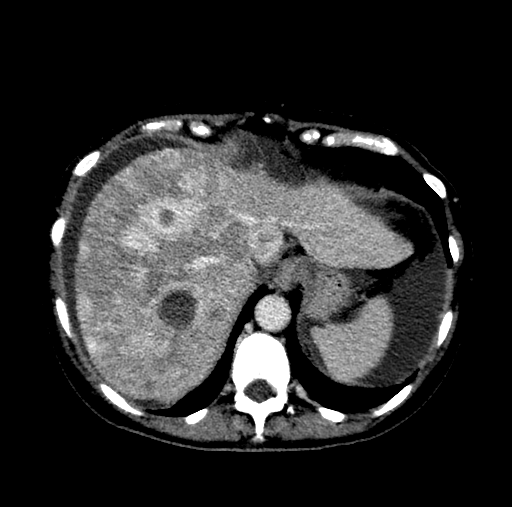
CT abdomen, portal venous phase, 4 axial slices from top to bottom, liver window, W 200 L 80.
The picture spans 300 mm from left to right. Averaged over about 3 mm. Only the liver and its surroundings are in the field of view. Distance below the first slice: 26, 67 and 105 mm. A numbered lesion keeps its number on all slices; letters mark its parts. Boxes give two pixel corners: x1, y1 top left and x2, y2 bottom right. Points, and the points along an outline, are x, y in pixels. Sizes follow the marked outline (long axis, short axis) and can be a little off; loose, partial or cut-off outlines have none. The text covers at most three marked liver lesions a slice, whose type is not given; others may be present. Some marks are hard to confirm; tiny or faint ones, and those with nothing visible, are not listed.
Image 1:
This slice shows at least five marked liver lesions. (1) Faintly hypoattenuating mass lesion, in the liver, at (158, 178). (2) Rounded hypoattenuating focal lesion, 24 x 24 mm, mainly in the right lobe, within x1=157 y1=290 x2=196 y2=330. (3) Hypoattenuating focal lesion, in the liver, at (163, 217). Lesion 1 measures about 85 HU against about 95 HU in the liver around it. Its outline is notched, as when neighboring lesions touch.
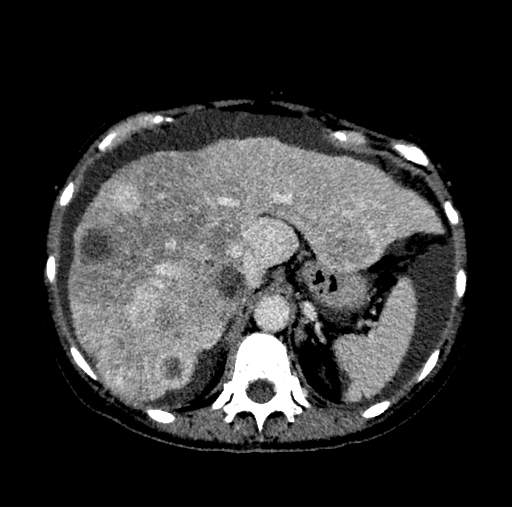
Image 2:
At least five marked liver lesions are seen on this slice. (4) Hypoattenuating lesion, in the right liver lobe, at (97, 247). (5) Faintly hypoattenuating lesion, in the liver, at (347, 251). (6) Poorly enhancing, hypoattenuating lesion, 22 x 19 mm, in the liver, within x1=212 y1=262 x2=245 y2=299.
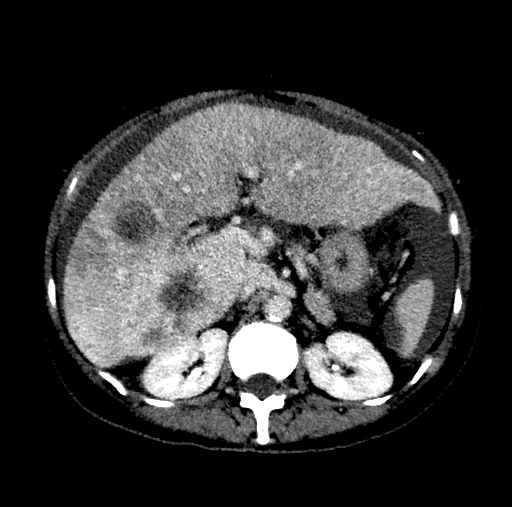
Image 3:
This slice shows at least two marked liver lesions. (7) Hypoattenuating lesion, 53 x 26 mm overall, mostly in the right hepatic lobe, outline 184,268 193,268 199,275 201,286 205,294 205,301 200,308 189,313 185,317 183,329 174,335 169,345 164,347 149,346 143,341 144,334 156,325 169,325 172,322 171,315 158,300 160,289 170,274. (8) 28 x 26 mm hypoattenuating, poorly enhancing lesion mainly in the right lobe, within x1=111 y1=201 x2=157 y2=244. Lesion 7 is hypoattenuating to the liver parenchyma by about 60 HU (60 versus 120 HU). It enhances only in part, measuring from about 20 to 105 HU.
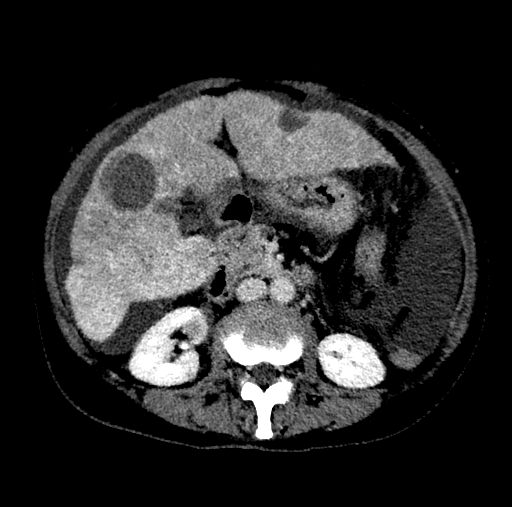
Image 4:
At least three marked liver lesions are seen on this slice. (9) 36 x 33 mm rounded hypoattenuating, poorly enhancing mass mainly in the right lobe, within x1=99 y1=153 x2=156 y2=210. (10) Hypoattenuating lesion, 16 x 14 mm, in the left liver lobe, within x1=279 y1=108 x2=306 y2=131. (11) Hypoattenuating lesion in the liver, at (164, 207). Lesion 9 measures about 40 HU against about 90 HU in the liver around it.
Impression: More than 15 liver lesions are marked in the scan in both lobes.